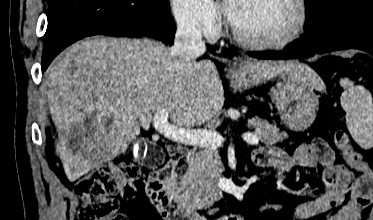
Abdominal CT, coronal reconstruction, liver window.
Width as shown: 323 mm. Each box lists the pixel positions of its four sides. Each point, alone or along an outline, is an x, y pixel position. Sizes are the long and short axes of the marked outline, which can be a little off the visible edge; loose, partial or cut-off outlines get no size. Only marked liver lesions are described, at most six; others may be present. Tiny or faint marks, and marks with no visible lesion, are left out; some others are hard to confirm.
At least two marked liver lesions are seen on this plane. (1) Large hypoattenuating lesion in the right lobe, at (91, 138). (2) Hypoattenuating lesion, 13 by 12 mm, in the right lobe, within left=65, top=61, right=79, bottom=74. Lesion 1's attenuation is about 60 HU; the adjacent liver is about 80 HU.